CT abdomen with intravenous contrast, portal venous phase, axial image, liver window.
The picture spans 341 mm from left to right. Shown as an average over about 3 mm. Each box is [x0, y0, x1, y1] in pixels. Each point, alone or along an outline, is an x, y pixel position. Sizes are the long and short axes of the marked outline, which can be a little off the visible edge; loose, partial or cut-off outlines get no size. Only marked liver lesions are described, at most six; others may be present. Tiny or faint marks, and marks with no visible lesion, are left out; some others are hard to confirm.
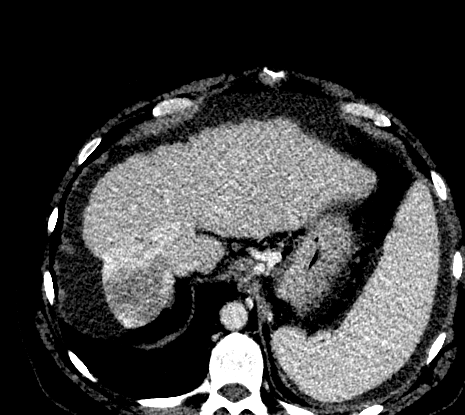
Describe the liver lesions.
Hypoattenuating mass mainly in the right lobe, subcapsular, about 58 x 45 mm.
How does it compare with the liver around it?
It measures about 85 HU against about 110 HU in the liver around it.
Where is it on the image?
Outline: 155,256 160,256 163,258 166,264 164,275 165,296 162,300 161,307 143,325 138,327 123,326 115,317 113,303 109,301 106,296 104,283 106,279 119,269 141,265.